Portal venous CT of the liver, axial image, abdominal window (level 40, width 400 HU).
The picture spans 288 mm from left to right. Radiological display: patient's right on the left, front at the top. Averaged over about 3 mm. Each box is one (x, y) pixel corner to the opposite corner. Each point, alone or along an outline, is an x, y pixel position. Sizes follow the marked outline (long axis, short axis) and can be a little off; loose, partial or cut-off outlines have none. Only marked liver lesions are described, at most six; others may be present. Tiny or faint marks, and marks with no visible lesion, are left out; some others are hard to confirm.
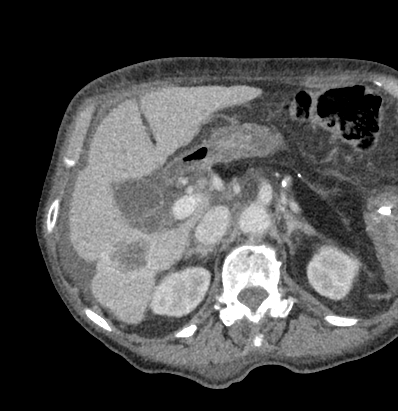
FINDINGS: There is a hypoattenuating, poorly enhancing lesion in the right liver lobe, measuring about 28 by 23 mm. Its attenuation is about 50 HU; the adjacent liver is about 110 HU. It lies within (111, 240) to (148, 271).
IMPRESSION: Hypoattenuating, poorly enhancing lesion in the right liver lobe, up to 2.8 cm here.